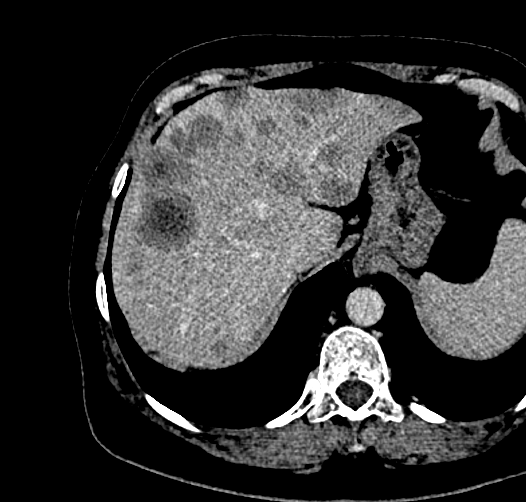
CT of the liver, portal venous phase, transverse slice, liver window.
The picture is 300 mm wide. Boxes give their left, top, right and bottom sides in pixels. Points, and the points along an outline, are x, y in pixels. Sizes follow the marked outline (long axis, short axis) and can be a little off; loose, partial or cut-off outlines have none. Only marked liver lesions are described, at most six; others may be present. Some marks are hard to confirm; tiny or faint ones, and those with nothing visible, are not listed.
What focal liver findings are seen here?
This slice shows at least eight marked areas, which belong to at least six liver lesions. (1a) Hypoattenuating part mostly in the right hepatic lobe, 82 by 37 mm overall, outline (199, 115) (215, 118) (222, 126) (223, 134) (216, 144) (197, 148) (188, 159) (190, 176) (181, 188) (195, 204) (196, 230) (183, 246) (160, 250) (142, 242) (135, 230) (141, 203) (147, 192) (139, 174) (139, 164) (151, 151) (166, 147) (175, 130) (184, 129). (2) Hypoattenuating lesion in the liver, at (289, 180). It is larger on the slices above. (3a) 29 by 15 mm hypoattenuating part in the left lobe, subcapsular, within left=293, top=92, right=339, bottom=125. (4) 20 by 16 mm hypoattenuating focal lesion in the left lobe, subcapsular, within left=319, top=176, right=354, bottom=203. (5) Round hypoattenuating, poorly enhancing lesion, 16 by 14 mm, in the liver, within left=221, top=85, right=248, bottom=109. (3b) Hypoattenuating part, 13 by 12 mm, in the left liver lobe, within left=321, top=142, right=343, bottom=164.
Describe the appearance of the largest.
Part 1a measures about 50 HU against about 80 HU in the liver around it. Its outline is notched, as when neighboring lesions touch.